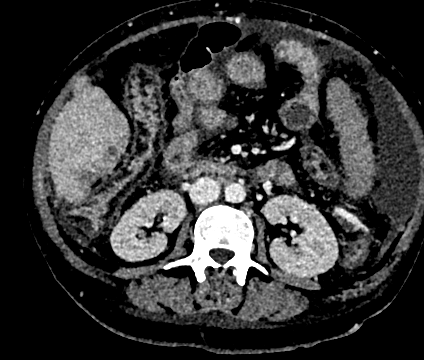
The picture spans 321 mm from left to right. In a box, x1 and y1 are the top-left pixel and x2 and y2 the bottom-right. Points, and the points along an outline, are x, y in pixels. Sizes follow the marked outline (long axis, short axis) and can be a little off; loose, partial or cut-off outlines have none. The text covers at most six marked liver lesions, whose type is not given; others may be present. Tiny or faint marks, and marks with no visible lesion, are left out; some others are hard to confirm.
CT abdomen, portal venous phase, axial slice, narrow liver window (level 70, width 180 HU).
This slice shows two marked liver lesions. (1) Poorly enhancing, hypoattenuating lesion in the right liver lobe, at (86, 178). (2) 6 mm hypoattenuating lesion in the right hepatic lobe, outline 111,147 115,149 114,154 110,154 108,151. At this size, lesion 2 is too small to characterize. Lesion 1 is hypoattenuating to the liver parenchyma by about 30 HU (60 versus 90 HU).